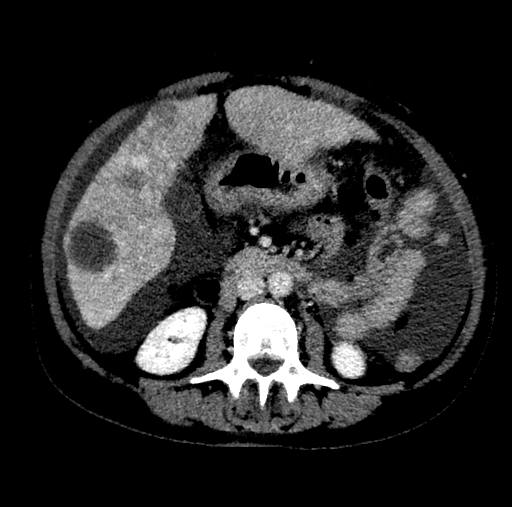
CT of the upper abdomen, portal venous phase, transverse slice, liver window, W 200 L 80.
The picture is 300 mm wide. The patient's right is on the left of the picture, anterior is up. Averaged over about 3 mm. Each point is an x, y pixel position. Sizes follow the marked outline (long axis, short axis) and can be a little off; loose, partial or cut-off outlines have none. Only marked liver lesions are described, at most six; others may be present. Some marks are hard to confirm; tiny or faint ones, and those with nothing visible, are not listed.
Three marked liver lesions are seen on this slice. (1) Rounded hypoattenuating lesion, 31 x 28 mm, in the right hepatic lobe, at (91, 247). (2) Round hypoattenuating focal lesion, 14 x 13 mm, in the liver, at (164, 115). (3) Hypoattenuating, poorly enhancing lesion in the right liver lobe, at (132, 180). It is larger on the slices above. Lesion 1 is hypoattenuating to the liver parenchyma by about 70 HU (30 versus 100 HU).